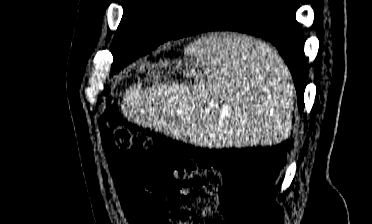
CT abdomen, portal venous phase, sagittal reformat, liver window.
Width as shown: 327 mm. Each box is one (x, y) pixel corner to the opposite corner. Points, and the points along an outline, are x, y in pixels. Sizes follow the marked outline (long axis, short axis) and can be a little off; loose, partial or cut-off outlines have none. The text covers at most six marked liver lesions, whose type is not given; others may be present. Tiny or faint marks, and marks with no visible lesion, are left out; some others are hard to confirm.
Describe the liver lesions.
There is a lobulated hypoattenuating lesion in the right lobe.
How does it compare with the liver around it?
It is hypoattenuating to the liver parenchyma by about 40 HU (50 versus 90 HU). It enhances only in part, measuring from about 20 to 85 HU. It could be a cluster of lesions or two adjacent lesions that have merged.
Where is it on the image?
Position: (183, 68).